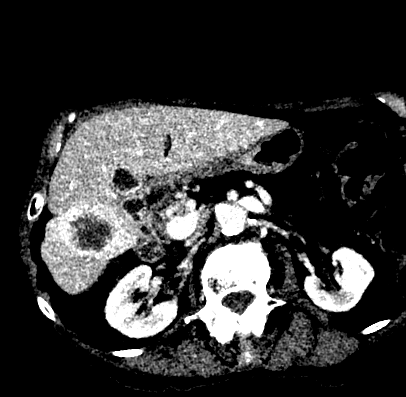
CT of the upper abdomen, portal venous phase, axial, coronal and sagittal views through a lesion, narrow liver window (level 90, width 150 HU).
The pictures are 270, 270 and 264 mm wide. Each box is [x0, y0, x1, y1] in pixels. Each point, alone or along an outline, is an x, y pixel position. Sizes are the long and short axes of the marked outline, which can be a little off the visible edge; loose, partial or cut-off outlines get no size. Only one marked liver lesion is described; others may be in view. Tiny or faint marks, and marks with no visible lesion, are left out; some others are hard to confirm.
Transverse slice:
This slice shows a hypoattenuating, poorly enhancing focal lesion in the right lobe, about 29 by 22 mm. Its attenuation is about 55 HU; the adjacent liver is about 145 HU. Its edge follows 86,215 105,221 112,227 111,237 99,249 83,248 79,246 74,239 71,223 78,217.
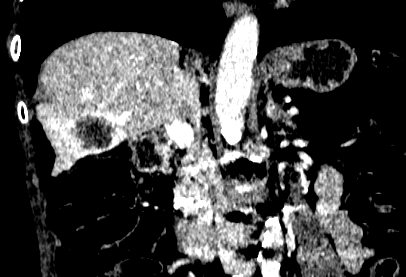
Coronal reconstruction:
28 by 23 mm. Outline: 85,116 101,117 110,123 113,128 112,141 107,147 86,148 83,147 82,143 75,138 73,133 74,125 78,119.
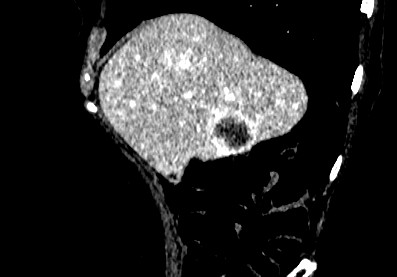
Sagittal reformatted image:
25 by 20 mm. Outline: 228,116 236,117 247,126 250,138 247,144 242,147 230,148 216,135 215,128 217,123.
Summary: The lesion spans 29 mm transverse, 24 mm anteroposterior and 22 mm craniocaudal, volume about 7.1 mL.